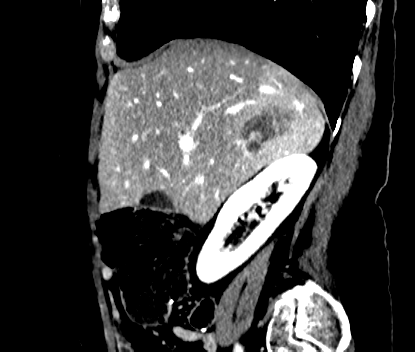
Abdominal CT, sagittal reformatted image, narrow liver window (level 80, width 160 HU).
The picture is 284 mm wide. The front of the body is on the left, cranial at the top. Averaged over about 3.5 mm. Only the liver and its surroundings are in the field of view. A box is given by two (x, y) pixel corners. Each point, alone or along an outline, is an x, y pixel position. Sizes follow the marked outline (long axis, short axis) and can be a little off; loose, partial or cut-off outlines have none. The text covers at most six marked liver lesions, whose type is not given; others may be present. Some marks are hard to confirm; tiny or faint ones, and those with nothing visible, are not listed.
Hypoattenuating lesion in the right lobe, posteriorly, about 40 by 24 mm. It measures about 75 HU against about 110 HU in the liver around it. It is heterogeneous, ranging from about 50 to 105 HU. Position: (240, 102)-(292, 151).